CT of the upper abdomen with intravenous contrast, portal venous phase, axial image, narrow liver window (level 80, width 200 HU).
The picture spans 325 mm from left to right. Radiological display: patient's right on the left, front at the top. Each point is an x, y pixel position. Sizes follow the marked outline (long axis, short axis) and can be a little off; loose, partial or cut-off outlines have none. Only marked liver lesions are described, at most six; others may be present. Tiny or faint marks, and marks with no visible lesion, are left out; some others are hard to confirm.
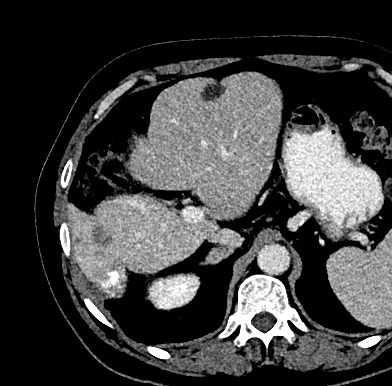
On this image: This slice shows three marked liver lesions. (1) Heterogeneous lesion, in the right lobe, toward the back, at (117, 280). This slice passes near its lower end. (2) Hypoattenuating focal lesion, 2.0 x 1.4 cm, in the left lobe, at (213, 90). (3) 1.7 x 1.1 cm ovoid hypoattenuating focal lesion in the right lobe, at (100, 237).
Conclusion: Multiple liver lesions in both lobes.